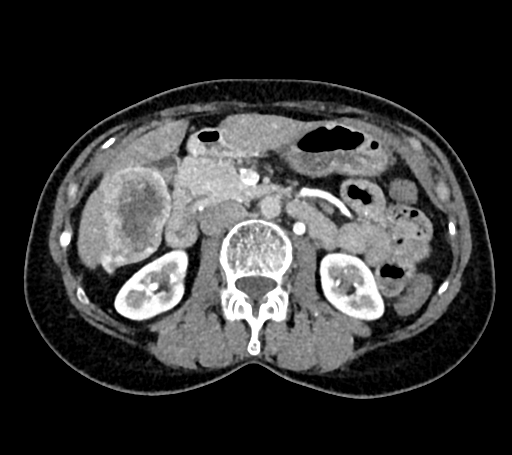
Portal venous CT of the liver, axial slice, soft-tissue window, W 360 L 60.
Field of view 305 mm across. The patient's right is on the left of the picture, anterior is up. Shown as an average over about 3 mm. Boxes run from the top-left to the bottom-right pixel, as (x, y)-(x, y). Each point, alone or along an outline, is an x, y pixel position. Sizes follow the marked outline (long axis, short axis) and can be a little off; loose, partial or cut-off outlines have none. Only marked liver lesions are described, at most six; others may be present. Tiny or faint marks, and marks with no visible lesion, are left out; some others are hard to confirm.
On this image: This slice shows a lesion with heterogeneous enhancement in the right hepatic lobe. It is partially enhancing, ranging from about 30 to 145 HU. Position: (133, 201).
Conclusion: Lesion with heterogeneous enhancement in the right hepatic lobe.